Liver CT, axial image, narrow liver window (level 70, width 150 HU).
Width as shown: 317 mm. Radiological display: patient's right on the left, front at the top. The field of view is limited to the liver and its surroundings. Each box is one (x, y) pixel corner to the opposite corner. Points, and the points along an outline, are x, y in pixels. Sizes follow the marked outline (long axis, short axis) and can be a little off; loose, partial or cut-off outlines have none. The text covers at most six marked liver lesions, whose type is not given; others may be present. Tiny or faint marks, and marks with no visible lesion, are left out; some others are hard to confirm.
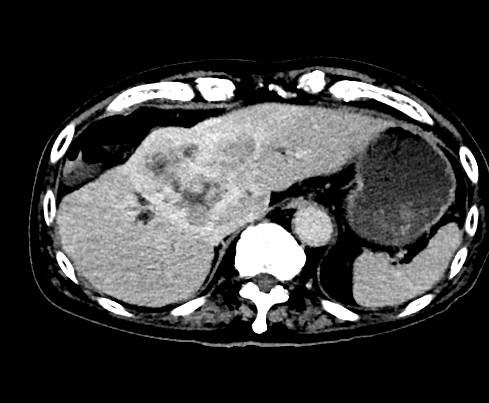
This slice shows a large hypoattenuating mass in the liver. Its attenuation is about 85 HU; the adjacent liver is about 110 HU. Its attenuation is heterogeneous, from about 50 to 110 HU. It may consist of adjoining lesions. It lies at (196, 194).